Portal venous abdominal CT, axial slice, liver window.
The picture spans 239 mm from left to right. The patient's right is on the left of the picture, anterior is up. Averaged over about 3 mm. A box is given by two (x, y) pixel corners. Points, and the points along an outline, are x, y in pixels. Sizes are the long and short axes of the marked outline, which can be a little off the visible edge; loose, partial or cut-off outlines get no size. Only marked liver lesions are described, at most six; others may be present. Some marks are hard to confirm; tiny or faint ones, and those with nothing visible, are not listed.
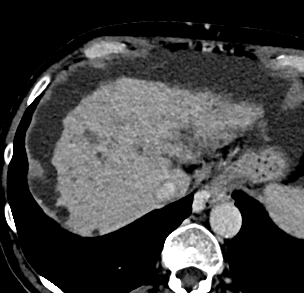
Four focal liver lesions are marked on this slice. (1) Hypoattenuating mass mainly in the left lobe, at (185, 138). (2) 15 by 10 mm ovoid poorly enhancing, hypoattenuating lesion in the right liver lobe, within (84, 129)-(100, 144). (3) 13 by 11 mm rounded hypoattenuating focal lesion in the right liver lobe, posteriorly, within (55, 206)-(68, 221). (4) Hypoattenuating lesion, 5 mm, in the right lobe, posteriorly, abutting the liver capsule, within (93, 229)-(98, 234). Lesion 4 is too small to characterize. Lesion 1's attenuation is about 60 HU; the adjacent liver is about 85 HU.